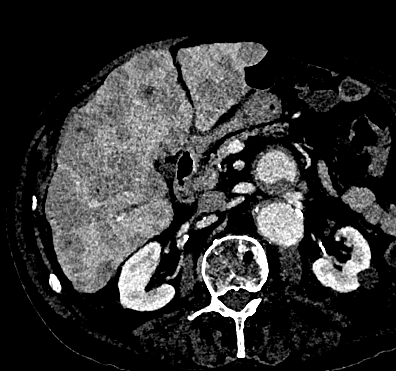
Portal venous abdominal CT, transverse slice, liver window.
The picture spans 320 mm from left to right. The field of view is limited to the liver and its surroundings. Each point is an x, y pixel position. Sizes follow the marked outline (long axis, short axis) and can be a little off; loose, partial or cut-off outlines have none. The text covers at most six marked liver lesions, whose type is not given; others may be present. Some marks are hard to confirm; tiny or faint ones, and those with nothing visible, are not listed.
One marked liver lesion appears as at least six separate parts on this slice. (1a) Large hypoattenuating part in the right hepatic lobe, subcapsular, at (106, 175). (1b) Hypoattenuating part in the left hepatic lobe, abutting the liver capsule, at (216, 95). (1c) Hypoattenuating part, 5.4 x 2.5 cm overall, in the liver, at (146, 63). (1d) Slightly hypoattenuating part mainly in the right lobe, at (159, 214). (1e) Hypoattenuating part, in the liver, at (174, 137). (1f) Oval hypoattenuating part, 2.0 x 1.5 cm, in the left lobe, subcapsular, at (248, 52). Part 1a's attenuation is about 75 HU; the adjacent liver is about 95 HU. It could be a cluster of lesions or two adjacent lesions that have merged.